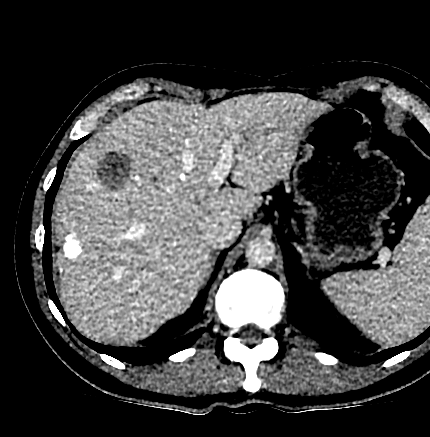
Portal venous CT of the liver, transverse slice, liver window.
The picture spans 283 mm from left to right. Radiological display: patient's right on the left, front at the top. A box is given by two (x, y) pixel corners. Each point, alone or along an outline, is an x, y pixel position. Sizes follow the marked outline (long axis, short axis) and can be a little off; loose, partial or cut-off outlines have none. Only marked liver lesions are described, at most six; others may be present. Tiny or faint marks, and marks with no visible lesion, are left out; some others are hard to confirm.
Description: Two focal liver lesions are marked on this slice. (1) Hypoattenuating, poorly enhancing lesion, 26 x 24 mm, in the right liver lobe, outline (107, 151) (122, 152) (131, 160) (131, 174) (125, 183) (117, 189) (107, 188) (100, 182) (96, 175) (97, 159) (102, 153). (2) 14 x 13 mm rounded markedly hyperattenuating lesion in the right hepatic lobe, outline (68, 239) (77, 241) (82, 248) (81, 253) (76, 258) (68, 258) (63, 252) (64, 244). Lesion 1's attenuation is about 55 HU; the adjacent liver is about 100 HU.
Conclusion: Multiple liver lesions in the right lobe, up to 2.6 cm here.